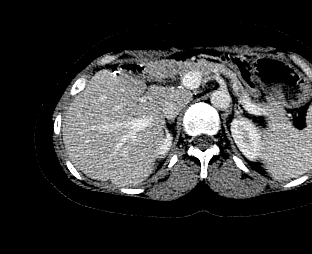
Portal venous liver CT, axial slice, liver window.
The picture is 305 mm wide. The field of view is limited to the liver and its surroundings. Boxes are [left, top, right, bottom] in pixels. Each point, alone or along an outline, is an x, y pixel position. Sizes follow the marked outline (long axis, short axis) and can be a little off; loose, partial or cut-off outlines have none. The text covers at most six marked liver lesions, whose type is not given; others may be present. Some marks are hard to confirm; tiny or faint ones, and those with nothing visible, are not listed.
A hypoattenuating lesion is seen in the right hepatic lobe, posteriorly; it measures about 0.4 cm on this slice. It is too small to characterize. It lies within [107, 180, 111, 183].